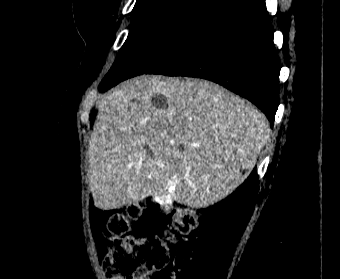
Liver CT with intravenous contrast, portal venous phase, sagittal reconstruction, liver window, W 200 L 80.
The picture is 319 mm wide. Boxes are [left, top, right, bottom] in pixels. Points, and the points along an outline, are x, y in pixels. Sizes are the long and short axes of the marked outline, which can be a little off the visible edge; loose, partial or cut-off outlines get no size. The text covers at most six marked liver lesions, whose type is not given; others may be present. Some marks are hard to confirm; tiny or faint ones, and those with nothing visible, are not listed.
{"findings": "This plane shows at least four marked liver lesions. (1) Rounded poorly enhancing, hypoattenuating lesion, 1.8 x 1.5 cm, in the right hepatic lobe, within [150, 93, 168, 109]. (2) Hypoattenuating focal lesion, 0.6 cm, in the right lobe, within [179, 144, 184, 150]. (3) Hypoattenuating lesion, in the right lobe, toward the back, at (243, 172). This plane passes near its edge. (4) Hypoattenuating lesion, 0.6 x 0.3 cm, in the right hepatic lobe, within [133, 99, 138, 102]. Lesions 2 and 4 are too small to characterize.", "appearance": "Lesion 1 measures about 45 HU against about 95 HU in the liver around it.", "impression": "Multiple liver lesions in the right lobe, up to 1.8 cm here. All are hypoattenuating to the liver."}